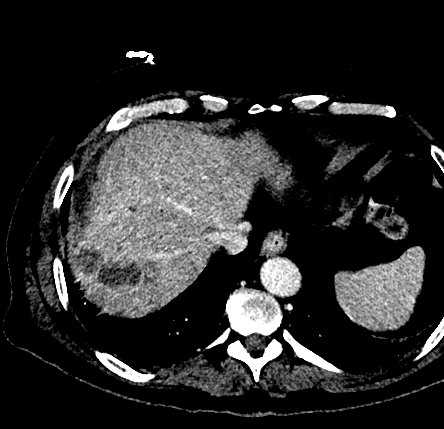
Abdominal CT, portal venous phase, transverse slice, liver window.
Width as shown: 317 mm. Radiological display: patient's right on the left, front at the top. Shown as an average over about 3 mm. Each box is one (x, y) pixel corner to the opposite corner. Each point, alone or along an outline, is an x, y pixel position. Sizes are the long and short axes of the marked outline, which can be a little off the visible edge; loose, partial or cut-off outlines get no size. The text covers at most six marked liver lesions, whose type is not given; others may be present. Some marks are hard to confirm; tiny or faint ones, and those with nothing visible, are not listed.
This slice shows a lobulated poorly enhancing, hypoattenuating mass in the right liver lobe, about 49 x 19 mm overall. It measures about 45 HU against about 85 HU in the liver around it. Its outline is notched, as when neighboring lesions touch. Its edge follows 83,248 92,249 98,252 105,261 136,264 141,272 139,280 135,284 124,284 115,287 101,283 95,274 86,273 77,266 75,257 77,253.